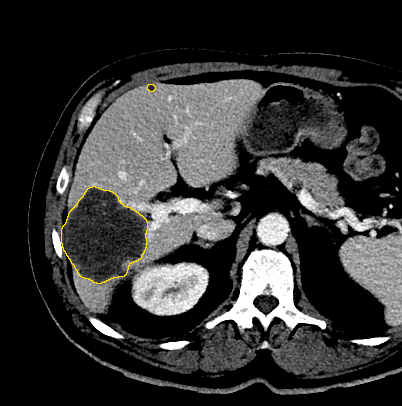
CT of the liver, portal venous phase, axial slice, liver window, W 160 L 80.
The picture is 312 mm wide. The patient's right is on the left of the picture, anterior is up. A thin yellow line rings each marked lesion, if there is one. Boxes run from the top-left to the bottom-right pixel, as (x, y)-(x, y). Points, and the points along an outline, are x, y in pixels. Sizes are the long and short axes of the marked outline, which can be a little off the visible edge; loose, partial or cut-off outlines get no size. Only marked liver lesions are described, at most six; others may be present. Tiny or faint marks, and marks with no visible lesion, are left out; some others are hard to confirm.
This slice shows two marked liver lesions. (1) 7.4 x 6.6 cm hypoattenuating lesion in the right liver lobe, at (101, 237). (2) Hypoattenuating focal lesion, 0.5 cm, in the liver, at (150, 87). Lesion 2 is too small to characterize. Lesion 1 is hypoattenuating to the liver parenchyma by about 65 HU (25 versus 90 HU). It is well circumscribed.